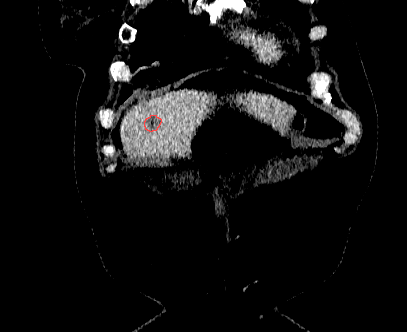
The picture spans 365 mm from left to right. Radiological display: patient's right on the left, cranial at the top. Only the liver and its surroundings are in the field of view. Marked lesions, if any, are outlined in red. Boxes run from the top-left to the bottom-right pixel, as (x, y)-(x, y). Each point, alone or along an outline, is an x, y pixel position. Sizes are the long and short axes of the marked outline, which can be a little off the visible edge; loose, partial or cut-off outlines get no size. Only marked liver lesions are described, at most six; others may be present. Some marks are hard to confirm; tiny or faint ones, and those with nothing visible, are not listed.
CT abdomen, portal venous phase, coronal reformat, narrow liver window (level 80, width 150 HU).
Description: There is a hypoattenuating lesion in the liver, measuring about 15 x 12 mm. It is hypoattenuating to the liver parenchyma by about 35 HU (65 versus 100 HU).
Conclusion: Hypoattenuating lesion, 1.5 cm, in the liver.